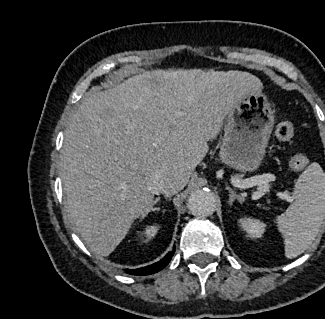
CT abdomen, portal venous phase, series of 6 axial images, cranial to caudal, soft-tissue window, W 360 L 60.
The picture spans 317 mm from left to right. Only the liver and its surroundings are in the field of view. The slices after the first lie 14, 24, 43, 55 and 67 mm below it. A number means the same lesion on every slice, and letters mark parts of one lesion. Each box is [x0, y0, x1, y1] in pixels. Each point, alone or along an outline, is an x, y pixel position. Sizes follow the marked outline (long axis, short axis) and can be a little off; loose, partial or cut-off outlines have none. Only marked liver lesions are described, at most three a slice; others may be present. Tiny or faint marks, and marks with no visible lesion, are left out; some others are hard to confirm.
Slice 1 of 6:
(1) A hypoattenuating lesion is seen in the left liver lobe; it measures about 12 x 9 mm on this slice. It measures about 55 HU against about 80 HU in the liver around it. Location on the image: [149, 76, 159, 85].
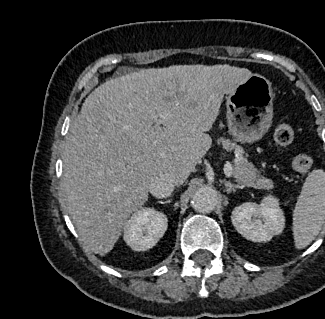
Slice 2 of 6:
There are at least three marked areas on this slice; they are parts of at least two liver lesions. (2a) Hypoattenuating part, in the left hepatic lobe, at (175, 81). It is larger on the slices below. (2b) Hypoattenuating part, in the left hepatic lobe, at (193, 104). This slice passes near its upper end. (3) 6 mm hypoattenuating lesion in the left liver lobe, within [165, 97, 170, 101]. Lesion 3 is too small to characterize. Part 2a measures about 65 HU against about 85 HU in the liver around it.
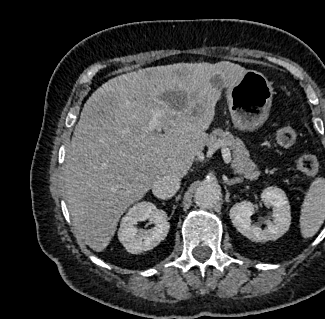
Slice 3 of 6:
Four focal liver lesions are marked on this slice. (2) Poorly enhancing, hypoattenuating lesion in the left liver lobe, at (176, 98). (4) Faintly hypoattenuating mass lesion, mostly in the right hepatic lobe, at (99, 111). (5) Hypoattenuating lesion, 14 x 13 mm, in the left lobe, within [210, 75, 223, 87]. Lesion 2 is hypoattenuating to the liver parenchyma by about 35 HU (45 versus 80 HU). It may consist of adjoining lesions.
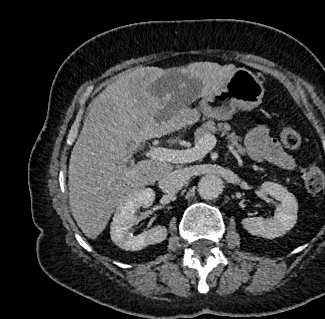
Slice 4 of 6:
This slice shows at least two marked liver lesions. (2) Large hypoattenuating lesion mainly in the left lobe, at (172, 93). (6) Hypoattenuating lesion in the liver, at (138, 124).
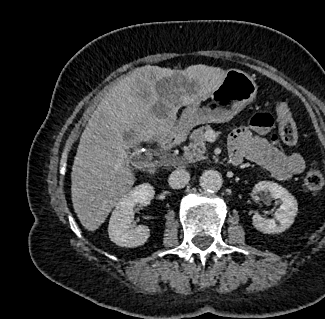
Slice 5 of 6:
Three focal liver lesions are marked on this slice. (2) Large poorly enhancing, hypoattenuating lesion, mainly in the left lobe, at (167, 93). (7) Poorly enhancing, hypoattenuating lesion, in the right liver lobe, at (131, 136). (4) Hypoattenuating lesion in the right hepatic lobe, anteriorly, at (101, 116). It is larger on the slices above. Lesion 2 is hypoattenuating to the liver parenchyma by about 35 HU (45 versus 80 HU).
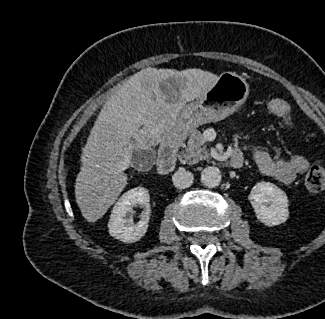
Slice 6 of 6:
This slice shows at least three marked areas, which belong to at least two liver lesions. (2a) Rounded poorly enhancing, hypoattenuating part mainly in the left lobe, at (172, 88). It is larger on the slices above. (2b) Hypoattenuating part, in the liver, at (147, 84). It is larger on the slices above. (7) Hypoattenuating lesion in the right hepatic lobe, at (132, 139). It is larger on the slices above. Part 2a measures about 40 HU against about 80 HU in the liver around it.
Summary: These slices show eight marked liver lesions in both lobes.